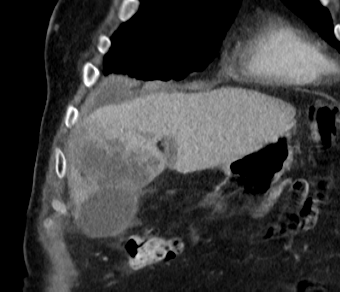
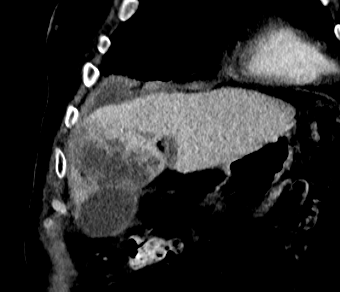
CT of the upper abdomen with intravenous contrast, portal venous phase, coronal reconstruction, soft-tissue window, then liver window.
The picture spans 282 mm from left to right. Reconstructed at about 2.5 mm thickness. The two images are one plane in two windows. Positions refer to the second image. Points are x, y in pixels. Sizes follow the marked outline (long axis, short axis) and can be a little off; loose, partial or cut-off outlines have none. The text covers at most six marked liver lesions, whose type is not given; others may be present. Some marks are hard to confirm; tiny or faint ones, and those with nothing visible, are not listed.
{"findings": "This plane shows at least two marked liver lesions. (1) Poorly enhancing, hypoattenuating mass, 80 by 48 mm, in the liver, at (104, 162). (2) Hypoattenuating lesion, in the liver, at (150, 136).", "appearance": "Lesion 1's attenuation is about 40 HU; the adjacent liver is about 85 HU.", "impression": "Multiple liver lesions, up to 8.0 cm here."}